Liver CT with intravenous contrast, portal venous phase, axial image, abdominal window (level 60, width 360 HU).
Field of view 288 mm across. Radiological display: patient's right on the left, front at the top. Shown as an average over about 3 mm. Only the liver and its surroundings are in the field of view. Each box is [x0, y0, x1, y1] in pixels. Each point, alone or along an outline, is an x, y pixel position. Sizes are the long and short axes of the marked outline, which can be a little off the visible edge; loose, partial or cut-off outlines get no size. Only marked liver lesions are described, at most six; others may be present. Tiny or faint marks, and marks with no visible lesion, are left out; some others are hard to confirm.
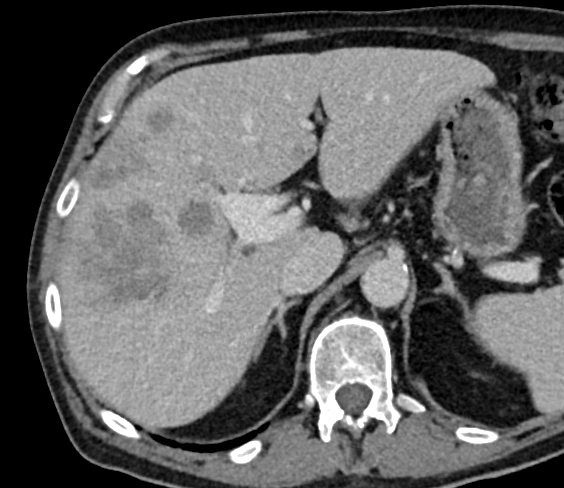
This slice shows at least six marked areas, which belong to at least four liver lesions. (1a) 5.6 x 5.0 cm hypoattenuating part in the right lobe, within [77, 201, 169, 306]. (1b) Ovoid hypoattenuating part, 3.3 x 1.9 cm, in the right liver lobe, anteriorly, within [88, 140, 147, 188]. (1c) 1.9 x 1.7 cm hypoattenuating, poorly enhancing part in the right lobe, within [178, 201, 212, 235]. (2) Hypoattenuating focal lesion, 1.5 x 1.2 cm, in the right liver lobe, toward the front, within [147, 107, 173, 133]. (3) 0.8 x 0.6 cm hypoattenuating lesion in the right liver lobe, within [243, 243, 256, 255]. (4) Hypoattenuating lesion in the left liver lobe, at (299, 151). At this size, lesion 3 is too small to characterize. Part 1a's attenuation is about 70 HU; the adjacent liver is about 105 HU.